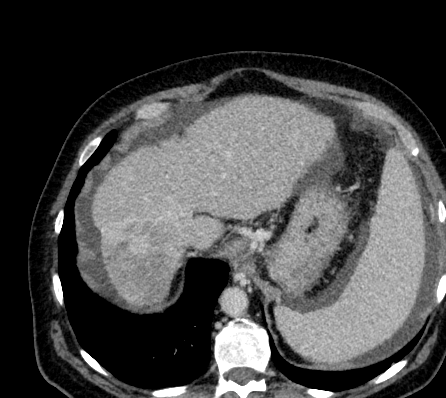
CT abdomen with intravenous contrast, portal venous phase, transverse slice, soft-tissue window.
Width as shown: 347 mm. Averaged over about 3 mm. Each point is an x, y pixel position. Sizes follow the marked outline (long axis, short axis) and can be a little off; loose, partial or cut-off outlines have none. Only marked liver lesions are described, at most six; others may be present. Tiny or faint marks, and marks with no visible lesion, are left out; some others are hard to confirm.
Findings: Hypoattenuating mass lesion mainly in the right lobe, about 60 by 53 mm. Its attenuation is about 85 HU; the adjacent liver is about 115 HU. It enhances unevenly, from about 60 to 120 HU.
Impression: Hypoattenuating mass lesion mainly in the right lobe, 6.0 cm on this slice.